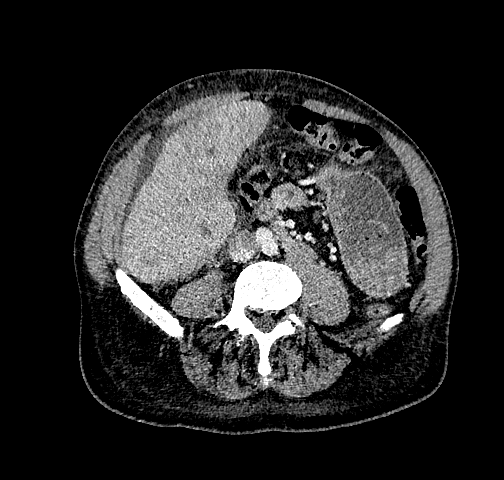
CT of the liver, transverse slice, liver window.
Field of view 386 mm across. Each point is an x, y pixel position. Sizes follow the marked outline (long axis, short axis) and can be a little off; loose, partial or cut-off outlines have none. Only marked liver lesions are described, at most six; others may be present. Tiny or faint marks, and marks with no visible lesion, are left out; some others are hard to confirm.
Two focal liver lesions are marked on this slice. (1) Oval hypoattenuating focal lesion, 1.0 x 0.7 cm, in the liver, at (205, 230). (2) Hypoattenuating lesion, 0.8 cm, in the liver, at (211, 152). At this size, lesion 2 is too small to characterize. Lesion 1 is hypoattenuating to the liver parenchyma by about 40 HU (30 versus 70 HU).